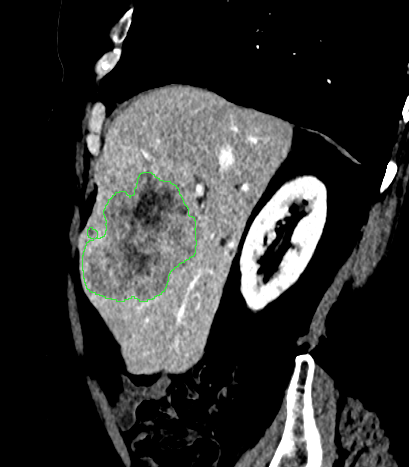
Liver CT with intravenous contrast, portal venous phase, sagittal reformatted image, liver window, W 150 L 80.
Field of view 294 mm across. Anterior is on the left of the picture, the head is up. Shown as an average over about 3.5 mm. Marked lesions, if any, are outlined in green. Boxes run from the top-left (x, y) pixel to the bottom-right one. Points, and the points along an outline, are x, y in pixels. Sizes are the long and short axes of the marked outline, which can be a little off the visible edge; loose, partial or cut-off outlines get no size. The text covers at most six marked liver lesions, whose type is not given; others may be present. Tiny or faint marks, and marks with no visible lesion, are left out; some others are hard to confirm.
FINDINGS: There is a hypoattenuating mass lesion in the liver, measuring about 97 by 71 mm. Its attenuation is about 75 HU; the adjacent liver is about 100 HU. It enhances only in part, measuring from about 35 to 100 HU.
IMPRESSION: Hypoattenuating mass lesion, 9.7 cm, in the liver.